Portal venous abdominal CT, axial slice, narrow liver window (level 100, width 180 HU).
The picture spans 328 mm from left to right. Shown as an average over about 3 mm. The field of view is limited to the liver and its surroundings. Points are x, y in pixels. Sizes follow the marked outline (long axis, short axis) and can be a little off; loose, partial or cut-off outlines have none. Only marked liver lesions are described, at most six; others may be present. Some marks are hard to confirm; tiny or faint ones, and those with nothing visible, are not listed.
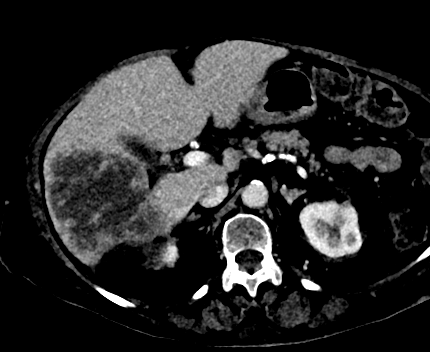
This slice shows a large hypoattenuating mass in the right liver lobe. It is larger on the slices above. It measures about 45 HU against about 110 HU in the liver around it. It is partially enhancing, ranging from about 25 to 85 HU. Location on the image: (100, 197).